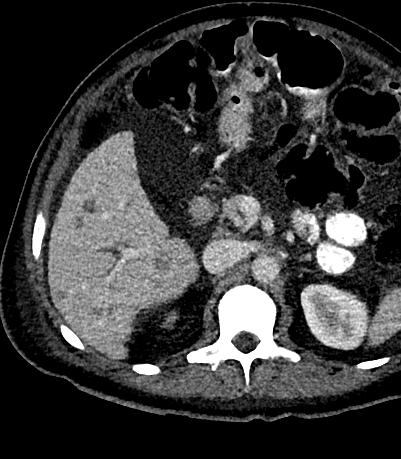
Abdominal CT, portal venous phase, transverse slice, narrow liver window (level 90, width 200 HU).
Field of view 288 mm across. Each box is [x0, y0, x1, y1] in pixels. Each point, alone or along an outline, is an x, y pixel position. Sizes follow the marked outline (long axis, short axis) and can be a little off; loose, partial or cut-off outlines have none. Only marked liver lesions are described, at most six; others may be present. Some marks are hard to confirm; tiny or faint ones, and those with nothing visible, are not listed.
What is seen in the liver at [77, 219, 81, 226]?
Hypoattenuating lesion in the right liver lobe, about 0.5 cm. It is too small to characterize.
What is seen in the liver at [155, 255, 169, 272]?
Rounded hypoattenuating lesion in the right liver lobe, about 1.3 x 1.1 cm. It is hypoattenuating to the liver parenchyma by about 25 HU (80 versus 105 HU).
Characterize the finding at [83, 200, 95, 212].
Round hypoattenuating lesion in the right liver lobe, about 1.0 x 0.9 cm. Its attenuation is about 65 HU; the adjacent liver is about 110 HU.